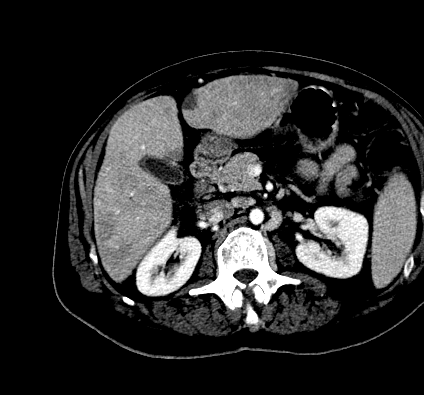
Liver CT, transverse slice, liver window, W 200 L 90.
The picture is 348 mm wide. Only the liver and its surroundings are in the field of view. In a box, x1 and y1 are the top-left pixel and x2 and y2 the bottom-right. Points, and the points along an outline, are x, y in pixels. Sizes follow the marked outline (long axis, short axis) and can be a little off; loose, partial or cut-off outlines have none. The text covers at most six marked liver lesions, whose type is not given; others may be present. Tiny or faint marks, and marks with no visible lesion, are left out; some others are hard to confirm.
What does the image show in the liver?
This slice shows three marked liver lesions. (1) Ovoid mildly hypoattenuating lesion in the right liver lobe, at (104, 228). This slice passes near its lower end. (2) Round hypoattenuating lesion, 1.3 x 1.1 cm, in the liver, subcapsular, outline 190,95 193,95 195,97 196,105 192,109 186,109 183,106 183,102. (3) Hypoattenuating lesion, in the liver, at (172, 156). This slice passes near its lower end.
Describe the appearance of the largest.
Lesion 1 is hypoattenuating to the liver parenchyma by about 15 HU (90 versus 105 HU).